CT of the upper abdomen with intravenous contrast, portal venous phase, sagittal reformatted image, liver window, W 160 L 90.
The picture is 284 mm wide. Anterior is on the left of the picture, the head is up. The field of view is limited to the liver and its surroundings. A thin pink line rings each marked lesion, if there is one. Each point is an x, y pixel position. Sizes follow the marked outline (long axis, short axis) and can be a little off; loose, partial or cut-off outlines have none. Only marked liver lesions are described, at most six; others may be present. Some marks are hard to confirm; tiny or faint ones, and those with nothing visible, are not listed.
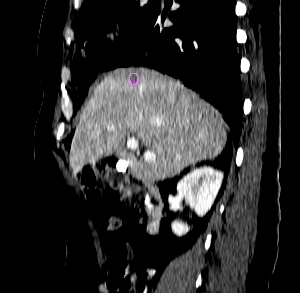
FINDINGS: Oval hypoattenuating focal lesion in the liver, about 1.0 x 0.7 cm. It measures about 75 HU against about 105 HU in the liver around it.
IMPRESSION: Oval hypoattenuating focal lesion in the liver, 1.0 cm on this plane.